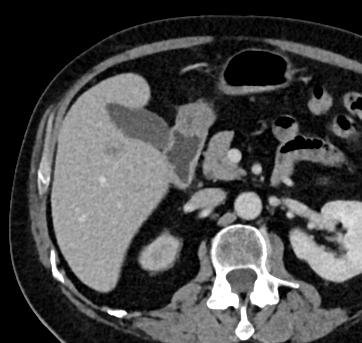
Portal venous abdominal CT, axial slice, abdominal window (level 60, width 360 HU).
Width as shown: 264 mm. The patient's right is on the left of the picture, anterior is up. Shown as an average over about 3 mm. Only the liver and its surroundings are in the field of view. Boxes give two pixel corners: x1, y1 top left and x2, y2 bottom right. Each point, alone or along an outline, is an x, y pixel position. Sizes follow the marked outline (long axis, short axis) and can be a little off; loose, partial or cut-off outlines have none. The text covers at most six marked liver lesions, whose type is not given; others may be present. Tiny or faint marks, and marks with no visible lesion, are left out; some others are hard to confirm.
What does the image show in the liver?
There is a rounded hypoattenuating lesion in the right hepatic lobe, measuring about 1.5 x 1.3 cm.
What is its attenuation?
It measures about 80 HU against about 105 HU in the liver around it.
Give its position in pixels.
Outline: 111,140 120,141 123,144 123,151 116,157 109,156 104,152 105,144.